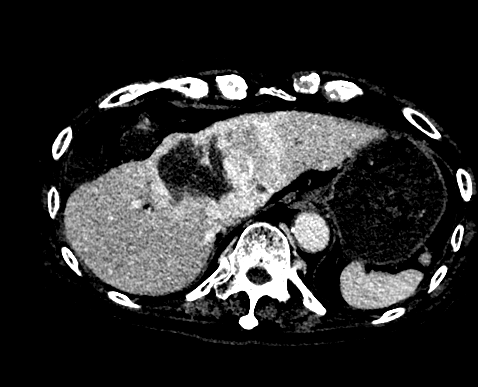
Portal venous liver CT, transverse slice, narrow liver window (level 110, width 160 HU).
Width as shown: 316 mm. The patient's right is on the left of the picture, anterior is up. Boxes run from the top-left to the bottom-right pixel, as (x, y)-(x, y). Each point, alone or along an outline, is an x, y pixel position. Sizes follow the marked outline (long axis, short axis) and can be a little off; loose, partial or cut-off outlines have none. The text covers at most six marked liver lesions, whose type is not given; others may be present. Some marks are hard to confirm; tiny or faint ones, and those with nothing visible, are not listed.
On this image: Large heterogeneously enhancing lesion in the liver. It enhances only in part, measuring from about 30 to 170 HU. Position: (240, 159).
Summary: Large heterogeneously enhancing lesion in the liver.